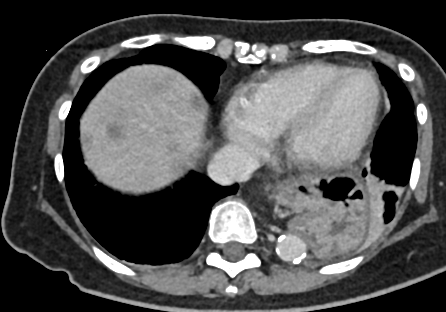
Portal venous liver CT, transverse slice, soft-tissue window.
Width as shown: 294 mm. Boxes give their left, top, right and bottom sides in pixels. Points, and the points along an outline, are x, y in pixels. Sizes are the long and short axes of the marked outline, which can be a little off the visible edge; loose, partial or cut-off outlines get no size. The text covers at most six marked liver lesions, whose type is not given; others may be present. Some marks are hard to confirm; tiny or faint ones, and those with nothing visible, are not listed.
There are six marked areas on this slice; they are parts of five liver lesions. (1) Rounded hypoattenuating, poorly enhancing lesion, 1.3 x 1.2 cm, in the right hepatic lobe, within left=106, top=121, right=123, bottom=140. (2a) Hypoattenuating part, in the liver, subcapsular, at (183, 164). This slice passes near its upper end. (3) Hypoattenuating lesion, 1.0 x 0.8 cm, in the liver, subcapsular, within left=190, top=94, right=202, bottom=108. (4) Hypoattenuating lesion in the liver, at (159, 86). (2b) Hypoattenuating part in the liver, at (172, 147). This slice passes near its upper end. (5) Hypoattenuating focal lesion in the right liver lobe, subcapsular, at (86, 141). Lesion 1 is hypoattenuating to the liver parenchyma by about 50 HU (45 versus 95 HU).